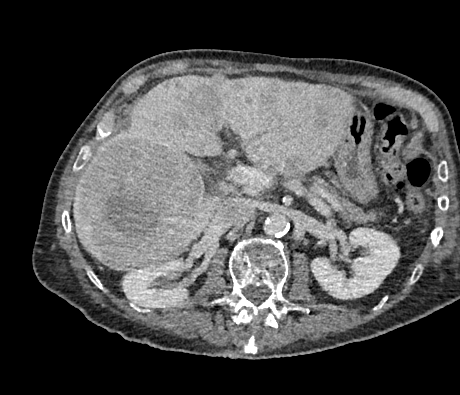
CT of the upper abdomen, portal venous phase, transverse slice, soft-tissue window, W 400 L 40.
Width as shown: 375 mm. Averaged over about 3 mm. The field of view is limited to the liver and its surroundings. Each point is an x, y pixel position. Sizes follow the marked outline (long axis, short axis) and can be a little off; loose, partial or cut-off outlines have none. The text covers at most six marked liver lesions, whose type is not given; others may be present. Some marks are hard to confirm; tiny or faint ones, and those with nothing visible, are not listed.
{"findings": "This slice shows four marked liver lesions. (1) Large hypoattenuating mass lesion, mainly in the right lobe, at (144, 196). (2) Hypoattenuating mass in the liver, at (206, 101). (3) Hypoattenuating lesion, 15 by 10 mm, in the left hepatic lobe, at (321, 121). (4) Hypoattenuating focal lesion, in the left lobe, at (292, 163).", "appearance": "Lesion 1's attenuation is about 85 HU; the adjacent liver is about 105 HU. It shows heterogeneous contrast enhancement, from about 40 to 115 HU.", "impression": "Four liver lesions in both lobes on this slice. All are hypoattenuating to the liver."}